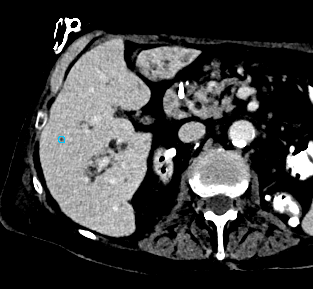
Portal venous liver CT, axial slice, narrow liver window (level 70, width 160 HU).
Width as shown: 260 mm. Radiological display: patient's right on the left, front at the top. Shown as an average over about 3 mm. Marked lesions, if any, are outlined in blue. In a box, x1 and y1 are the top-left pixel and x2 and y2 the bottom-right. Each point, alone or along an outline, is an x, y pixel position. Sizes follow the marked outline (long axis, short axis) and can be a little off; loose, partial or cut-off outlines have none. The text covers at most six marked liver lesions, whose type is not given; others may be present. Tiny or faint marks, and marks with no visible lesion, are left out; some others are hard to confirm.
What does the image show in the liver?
A hypoattenuating lesion is seen in the right liver lobe; it measures about 0.5 cm on this slice. At this size it is too small to characterize.